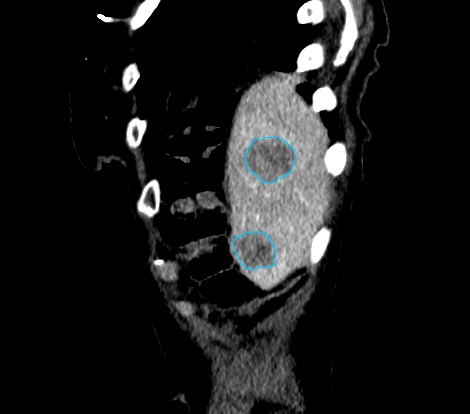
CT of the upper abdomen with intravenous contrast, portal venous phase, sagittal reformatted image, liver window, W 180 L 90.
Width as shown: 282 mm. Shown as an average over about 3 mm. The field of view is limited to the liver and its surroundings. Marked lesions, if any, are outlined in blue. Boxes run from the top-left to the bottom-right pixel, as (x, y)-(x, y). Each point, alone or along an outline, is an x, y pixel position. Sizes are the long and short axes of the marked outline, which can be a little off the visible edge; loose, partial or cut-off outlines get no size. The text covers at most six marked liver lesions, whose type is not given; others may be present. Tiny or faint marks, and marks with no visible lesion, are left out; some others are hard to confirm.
- Findings: Two marked liver lesions are seen on this plane. (1) Round hypoattenuating focal lesion, 29 x 27 mm, in the right hepatic lobe, at (269, 159). (2) Hypoattenuating focal lesion, 27 x 22 mm, in the right hepatic lobe, at (255, 250).
- Appearance: Lesion 1 measures about 80 HU against about 110 HU in the liver around it.
- Impression: Two liver lesions in the right lobe, the largest 2.9 cm on this plane.